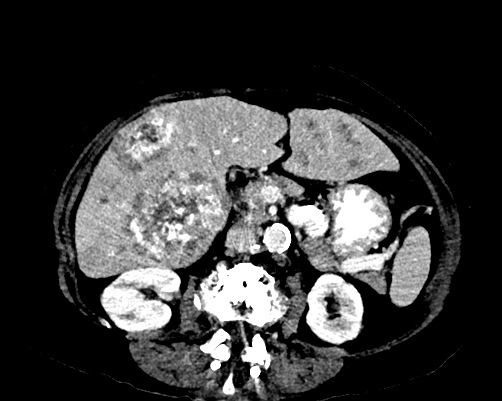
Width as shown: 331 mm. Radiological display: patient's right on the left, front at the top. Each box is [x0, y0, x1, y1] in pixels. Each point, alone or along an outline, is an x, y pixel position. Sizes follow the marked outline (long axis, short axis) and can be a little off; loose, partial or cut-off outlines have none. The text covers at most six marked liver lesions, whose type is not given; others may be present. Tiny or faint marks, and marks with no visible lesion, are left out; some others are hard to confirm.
CT abdomen, portal venous phase, transverse slice, liver window.
FINDINGS: This slice shows at least five marked areas, which belong to at least three liver lesions. (1a) Heterogeneously enhancing part, 6.8 x 5.2 cm, in the liver, abutting the liver capsule, outline 194,172 204,174 219,187 227,202 225,219 209,245 198,257 185,265 172,266 149,254 142,253 137,248 135,240 129,233 131,206 137,194 163,192 175,183 185,180. (1b) 4.6 x 3.0 cm part with heterogeneous enhancement in the liver, outline 153,110 163,111 172,124 171,133 160,142 161,154 157,158 146,162 138,171 134,172 120,166 115,161 111,151 116,136 122,130 146,119 149,113. (2) Hypoattenuating focal lesion in the left hepatic lobe, at (301, 157). (3a) Hypoattenuating part in the left hepatic lobe, at (344, 129). It is larger on the slices below. (3b) Hypoattenuating part, in the left liver lobe, at (354, 163). This slice passes near its upper end. Part 1a's values run from about 70 to 200 HU.
Summary: Multiple liver lesions, up to 6.8 cm here.